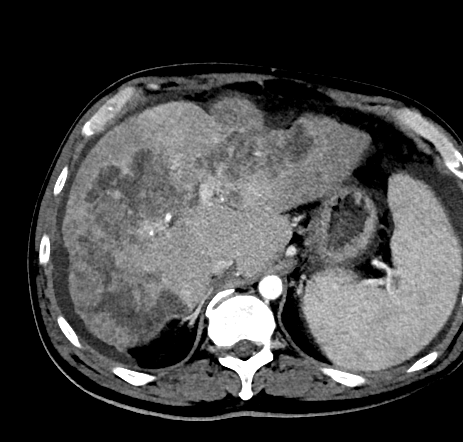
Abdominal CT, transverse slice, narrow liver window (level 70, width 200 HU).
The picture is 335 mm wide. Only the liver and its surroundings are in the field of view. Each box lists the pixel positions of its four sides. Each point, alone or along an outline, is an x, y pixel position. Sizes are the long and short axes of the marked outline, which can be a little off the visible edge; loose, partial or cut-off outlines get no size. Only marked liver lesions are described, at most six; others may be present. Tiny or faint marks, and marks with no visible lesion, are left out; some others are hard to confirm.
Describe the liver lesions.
One marked liver lesion appears as at least three separate parts on this slice. (1a) Hypoattenuating part, 13.8 x 8.6 cm overall, mainly in the right lobe, within left=71, top=149, right=187, bottom=337. (1b) Large hypoattenuating part, in the left hepatic lobe, at (272, 147). (1c) Round hypoattenuating part, 1.1 x 1.0 cm, in the left lobe, within left=226, top=191, right=240, bottom=204.
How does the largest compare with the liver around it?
Part 1a is hypoattenuating to the liver parenchyma by about 25 HU (55 versus 80 HU). It could be a cluster of lesions or two adjacent lesions that have merged.